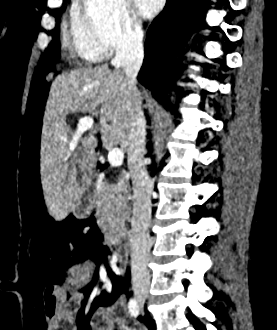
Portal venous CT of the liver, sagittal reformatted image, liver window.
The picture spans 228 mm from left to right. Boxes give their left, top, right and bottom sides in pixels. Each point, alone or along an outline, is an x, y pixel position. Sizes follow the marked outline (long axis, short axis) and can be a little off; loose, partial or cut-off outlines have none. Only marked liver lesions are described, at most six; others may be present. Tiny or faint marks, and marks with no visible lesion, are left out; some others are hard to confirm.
Hypoattenuating mass lesion in the liver. Its attenuation is about 75 HU; the adjacent liver is about 95 HU. It lies at (84, 163).